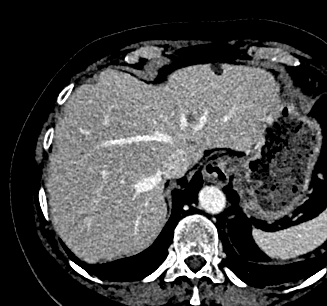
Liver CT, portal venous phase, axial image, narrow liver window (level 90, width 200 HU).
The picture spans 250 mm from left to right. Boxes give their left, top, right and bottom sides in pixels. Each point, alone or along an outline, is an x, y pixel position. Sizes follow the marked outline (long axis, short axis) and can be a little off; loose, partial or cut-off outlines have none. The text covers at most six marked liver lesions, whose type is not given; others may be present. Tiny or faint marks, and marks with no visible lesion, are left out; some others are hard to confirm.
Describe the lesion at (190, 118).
Hypoattenuating focal lesion in the left liver lobe. This slice passes near its lower end.
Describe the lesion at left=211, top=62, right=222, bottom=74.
Ovoid hypoattenuating lesion in the left liver lobe, about 11 x 8 mm. It is hypoattenuating to the liver parenchyma by about 90 HU (20 versus 110 HU). It is well circumscribed.